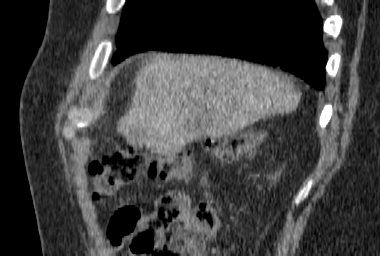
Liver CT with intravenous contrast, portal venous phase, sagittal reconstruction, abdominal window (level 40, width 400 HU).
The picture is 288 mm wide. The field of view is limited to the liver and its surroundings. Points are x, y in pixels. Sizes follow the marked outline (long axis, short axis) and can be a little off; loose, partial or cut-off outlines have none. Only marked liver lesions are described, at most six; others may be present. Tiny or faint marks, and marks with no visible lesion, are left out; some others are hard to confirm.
- Findings: This plane shows two marked liver lesions. (1) 30 by 26 mm rounded hypoattenuating mass lesion in the right lobe, at (197, 116). (2) Hypoattenuating lesion in the right lobe, at (137, 134).
- Appearance: Lesion 1 measures about 50 HU against about 70 HU in the liver around it.
- Impression: Two liver lesions in the right lobe, the largest 3.0 cm on this plane.